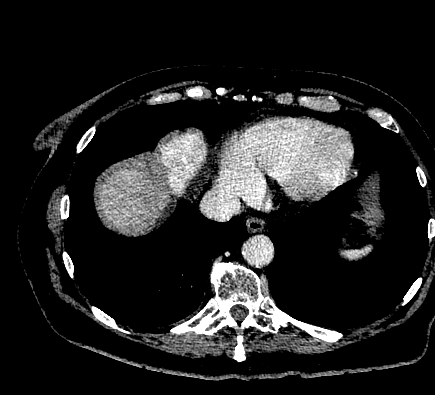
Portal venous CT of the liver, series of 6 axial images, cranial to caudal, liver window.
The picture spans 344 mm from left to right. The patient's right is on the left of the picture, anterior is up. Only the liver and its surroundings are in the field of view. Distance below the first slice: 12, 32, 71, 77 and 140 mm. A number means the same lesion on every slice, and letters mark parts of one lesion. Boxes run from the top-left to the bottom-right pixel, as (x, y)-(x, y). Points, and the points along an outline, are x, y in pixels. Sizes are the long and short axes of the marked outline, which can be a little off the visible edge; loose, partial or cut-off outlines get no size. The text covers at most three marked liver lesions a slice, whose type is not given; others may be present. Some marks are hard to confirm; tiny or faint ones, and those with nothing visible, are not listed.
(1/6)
(1) Ovoid hyperattenuating lesion in the liver. It is larger on the slices below. It measures about 125 HU against about 90 HU in the liver around it. Position: (185, 153).
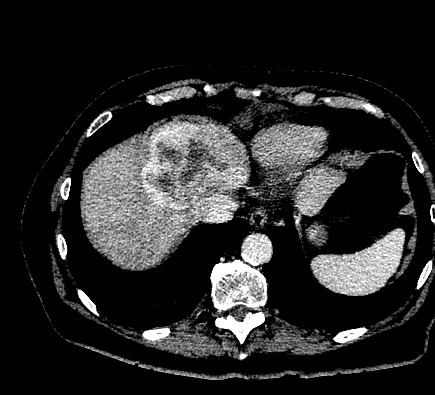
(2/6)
(1) There is an oval lesion with heterogeneous contrast enhancement in the liver, subcapsular, measuring about 85 x 64 mm. It is partially enhancing, ranging from about 30 to 135 HU. Its bounding box is (144, 124)-(248, 203).
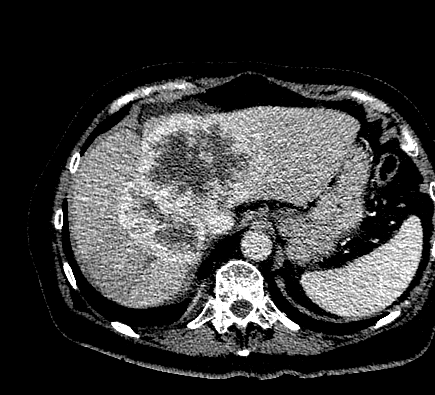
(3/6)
(1) This slice shows a lesion with heterogeneous enhancement in the liver, about 118 x 84 mm. It is partially enhancing, ranging from about 20 to 135 HU. Position: (121, 117)-(246, 262).
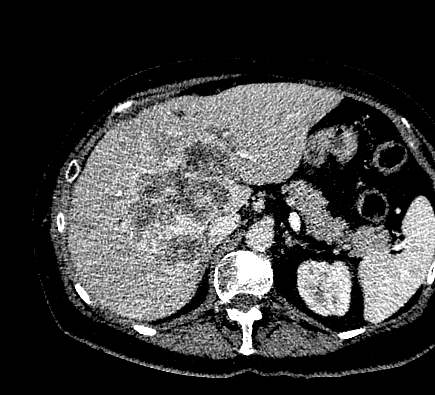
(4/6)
Two marked liver lesions are seen on this slice. (1) Hypoattenuating mass lesion, 104 x 67 mm overall, in the liver, within (128, 142)-(231, 265). (2) 6 mm hypoattenuating focal lesion in the liver, within (176, 111)-(182, 116). At this size, lesion 2 is too small to characterize. Lesion 1 is hypoattenuating to the liver parenchyma by about 30 HU (65 versus 95 HU). It enhances only in part, measuring from about 25 to 110 HU.
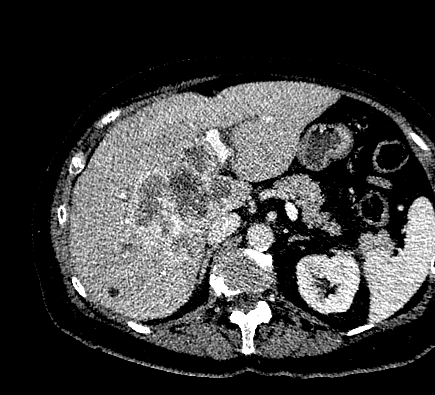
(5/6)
This slice shows at least three marked areas, which belong to at least two liver lesions. (1a) Hypoattenuating part in the liver, 82 x 51 mm overall, outline (193, 146) (202, 146) (208, 152) (211, 157) (208, 173) (227, 180) (230, 185) (229, 194) (220, 203) (210, 202) (203, 217) (178, 214) (170, 198) (164, 196) (161, 199) (160, 220) (148, 225) (137, 225) (136, 208) (141, 183) (152, 176) (166, 178) (183, 163) (185, 150). (1b) Hypoattenuating part in the right hepatic lobe, at (182, 242). (3) Hypoattenuating focal lesion, 8 mm, in the right lobe, posteriorly, within (109, 288)-(118, 296). At this size, lesion 3 is too small to characterize. Part 1a measures about 60 HU against about 100 HU in the liver around it. It enhances only in part, measuring from about 25 to 105 HU.
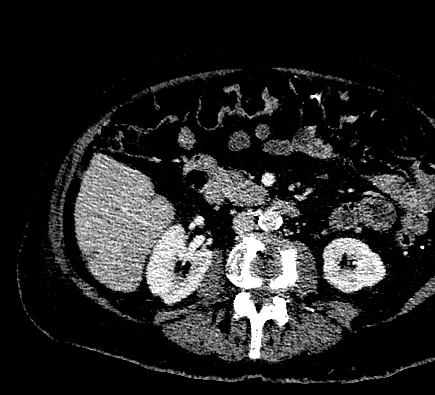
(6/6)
(4) There is a hypoattenuating lesion in the right hepatic lobe, posteriorly, measuring about 8 x 6 mm. At this size it is too small to characterize. Its bounding box is (88, 251)-(97, 258).
Conclusion: The scan holds four marked liver lesions in both lobes.